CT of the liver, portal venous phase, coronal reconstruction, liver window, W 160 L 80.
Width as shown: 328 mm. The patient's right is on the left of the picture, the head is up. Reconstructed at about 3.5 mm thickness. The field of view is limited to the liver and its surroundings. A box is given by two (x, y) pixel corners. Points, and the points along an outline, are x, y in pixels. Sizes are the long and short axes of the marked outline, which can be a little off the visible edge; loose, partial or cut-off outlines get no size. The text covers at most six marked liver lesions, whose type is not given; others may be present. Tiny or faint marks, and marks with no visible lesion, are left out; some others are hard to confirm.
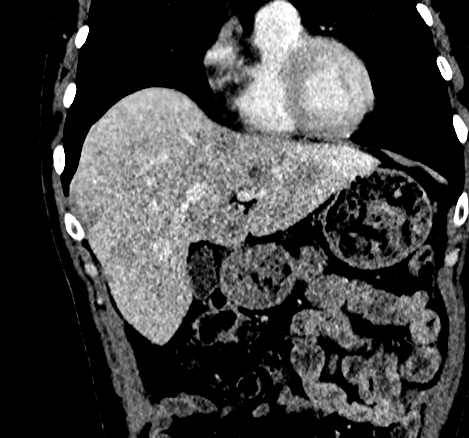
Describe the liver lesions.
This plane shows at least five marked liver lesions. (1) Mildly hypoattenuating lesion, in the left hepatic lobe, at (222, 224). (2) Hypoattenuating lesion in the left liver lobe, at (260, 174). (3) Hypoattenuating focal lesion, in the right liver lobe, at (124, 250). (4) Hypoattenuating focal lesion, in the right hepatic lobe, at (92, 217). (5) 6 x 4 mm hypoattenuating lesion in the left hepatic lobe, outline (281, 154) (283, 154) (284, 158) (282, 161) (278, 161) (278, 157). Lesion 5 is too small to characterize.
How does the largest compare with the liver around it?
Lesion 1 measures about 80 HU against about 95 HU in the liver around it.